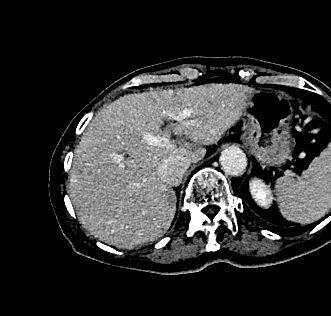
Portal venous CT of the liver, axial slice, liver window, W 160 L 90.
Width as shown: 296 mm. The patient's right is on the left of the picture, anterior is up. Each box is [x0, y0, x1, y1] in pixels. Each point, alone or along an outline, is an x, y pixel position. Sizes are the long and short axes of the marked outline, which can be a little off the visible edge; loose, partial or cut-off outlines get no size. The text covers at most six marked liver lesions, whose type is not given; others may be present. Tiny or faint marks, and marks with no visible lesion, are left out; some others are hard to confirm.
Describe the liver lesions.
Hyperattenuating focal lesion in the right liver lobe.
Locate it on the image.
It lies at (72, 179).